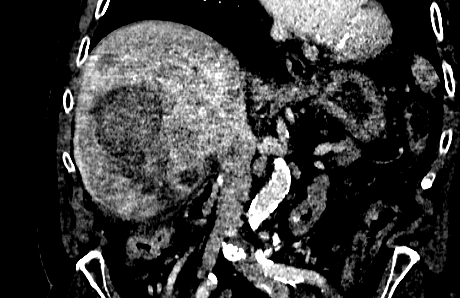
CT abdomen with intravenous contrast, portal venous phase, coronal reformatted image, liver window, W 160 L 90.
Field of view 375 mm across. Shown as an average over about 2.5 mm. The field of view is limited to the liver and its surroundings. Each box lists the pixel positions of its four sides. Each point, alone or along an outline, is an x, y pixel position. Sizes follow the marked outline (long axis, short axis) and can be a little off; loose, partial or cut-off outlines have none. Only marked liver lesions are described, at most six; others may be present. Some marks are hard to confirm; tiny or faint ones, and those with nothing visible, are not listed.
On this image: Two marked liver lesions are seen on this plane. (1) Large hypoattenuating mass in the right liver lobe, at (135, 158). (2) 15 by 12 mm hypoattenuating lesion in the right liver lobe, within left=97, top=55, right=111, bottom=71. Lesion 1's attenuation is about 65 HU; the adjacent liver is about 110 HU. It is partially enhancing, ranging from about 25 to 105 HU.
IMPRESSION: Multiple liver lesions in the right lobe.